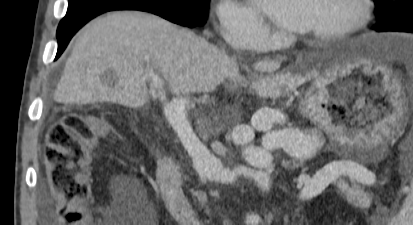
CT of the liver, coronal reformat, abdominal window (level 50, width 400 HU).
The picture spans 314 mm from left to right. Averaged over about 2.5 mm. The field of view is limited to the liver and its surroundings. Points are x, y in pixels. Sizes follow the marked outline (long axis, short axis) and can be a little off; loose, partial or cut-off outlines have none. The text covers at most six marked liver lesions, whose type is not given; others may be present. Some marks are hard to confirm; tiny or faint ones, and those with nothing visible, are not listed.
Findings: A rounded hypoattenuating lesion is seen in the right liver lobe; it measures about 1.6 x 1.4 cm on this plane. Its attenuation is about 45 HU; the adjacent liver is about 90 HU.
IMPRESSION: Rounded hypoattenuating lesion in the right liver lobe, 1.6 cm on this plane.